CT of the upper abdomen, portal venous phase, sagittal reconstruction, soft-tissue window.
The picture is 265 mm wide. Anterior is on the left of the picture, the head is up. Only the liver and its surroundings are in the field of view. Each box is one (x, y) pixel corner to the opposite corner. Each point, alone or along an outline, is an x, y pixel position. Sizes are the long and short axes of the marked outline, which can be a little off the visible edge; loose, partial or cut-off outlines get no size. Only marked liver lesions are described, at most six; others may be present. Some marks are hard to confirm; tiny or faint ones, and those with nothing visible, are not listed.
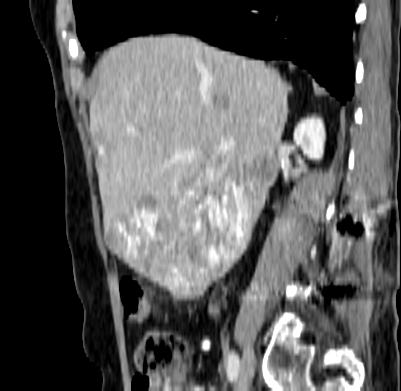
On this image: At least two marked liver lesions are seen on this plane. (1) Large lesion with heterogeneous enhancement, in the liver, at (179, 244). (2) Hypoattenuating lesion, 1.4 x 1.1 cm, in the liver, within (213, 91) to (228, 108). Lesion 1's values run from about 80 to 205 HU. It could be a cluster of lesions or two adjacent lesions that have merged.
IMPRESSION: Multiple liver lesions.